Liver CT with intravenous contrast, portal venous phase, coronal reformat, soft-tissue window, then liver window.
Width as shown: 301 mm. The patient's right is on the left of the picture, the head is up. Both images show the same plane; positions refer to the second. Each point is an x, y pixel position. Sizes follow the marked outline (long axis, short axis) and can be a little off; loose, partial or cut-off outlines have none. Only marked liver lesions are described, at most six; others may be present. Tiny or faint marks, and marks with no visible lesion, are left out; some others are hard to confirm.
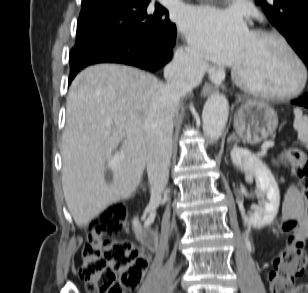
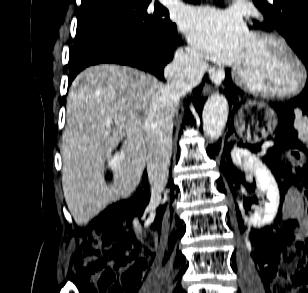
On this image: At least two marked liver lesions are seen on this plane. (1) Ovoid hypoattenuating focal lesion, 16 by 9 mm, in the right hepatic lobe, at (108, 175). (2) Hypoattenuating focal lesion, in the right liver lobe, at (141, 115). Lesion 1's attenuation is about 10 HU; the adjacent liver is about 110 HU. Its margin is well defined.
Conclusion: Multiple liver lesions in the right lobe.